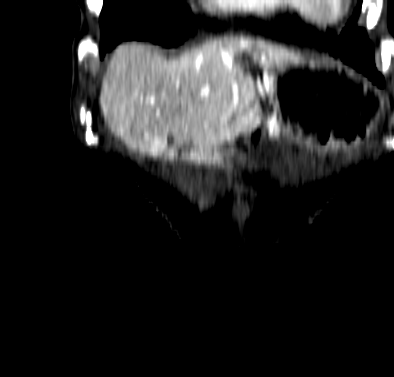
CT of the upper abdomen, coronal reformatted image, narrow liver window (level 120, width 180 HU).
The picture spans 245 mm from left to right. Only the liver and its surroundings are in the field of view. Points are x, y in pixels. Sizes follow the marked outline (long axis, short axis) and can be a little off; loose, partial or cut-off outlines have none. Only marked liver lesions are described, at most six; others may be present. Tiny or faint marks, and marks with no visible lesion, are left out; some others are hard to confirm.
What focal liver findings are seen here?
Hypoattenuating lesion in the left hepatic lobe.
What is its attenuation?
Its attenuation is about 85 HU; the adjacent liver is about 150 HU. It is well circumscribed.
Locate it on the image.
It lies at (244, 63).